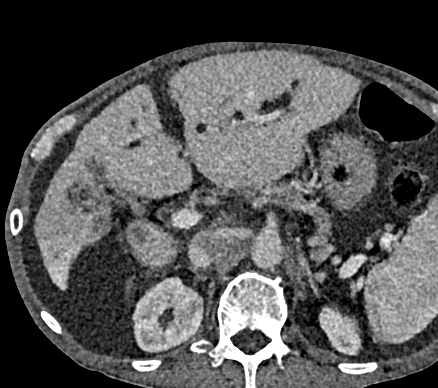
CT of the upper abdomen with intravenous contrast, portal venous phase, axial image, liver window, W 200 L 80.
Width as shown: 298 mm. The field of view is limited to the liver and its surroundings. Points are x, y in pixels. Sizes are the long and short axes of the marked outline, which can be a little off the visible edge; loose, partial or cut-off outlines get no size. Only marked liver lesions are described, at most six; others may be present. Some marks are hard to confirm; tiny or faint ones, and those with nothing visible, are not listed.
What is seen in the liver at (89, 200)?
Lobulated hypoattenuating mass in the right lobe. This slice passes near its lower end. It measures about 65 HU against about 90 HU in the liver around it. It is partially enhancing, ranging from about 35 to 90 HU. It could be a cluster of lesions or two adjacent lesions that have merged.
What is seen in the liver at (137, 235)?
Rounded hypoattenuating focal lesion in the right liver lobe. It is larger on the slices above. It is hypoattenuating to the liver parenchyma by about 25 HU (65 versus 90 HU).
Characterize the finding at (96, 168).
Hypoattenuating, poorly enhancing lesion in the right hepatic lobe, about 15 x 10 mm. Its attenuation is about 55 HU; the adjacent liver is about 95 HU.